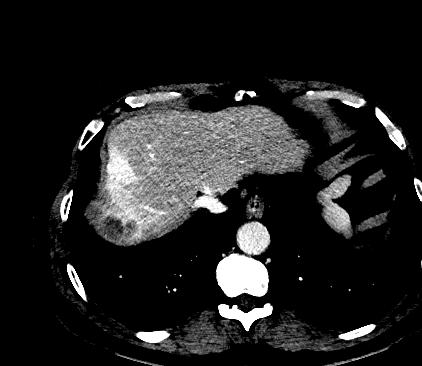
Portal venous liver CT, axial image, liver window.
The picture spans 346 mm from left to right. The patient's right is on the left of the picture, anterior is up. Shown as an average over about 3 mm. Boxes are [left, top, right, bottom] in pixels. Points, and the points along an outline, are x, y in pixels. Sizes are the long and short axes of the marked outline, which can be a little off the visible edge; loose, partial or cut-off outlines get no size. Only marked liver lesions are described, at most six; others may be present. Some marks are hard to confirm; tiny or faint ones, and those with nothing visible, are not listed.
Findings: There is a lobulated hypoattenuating lesion in the liver, subcapsular, measuring about 4.4 x 1.9 cm overall. Its attenuation is about 65 HU; the adjacent liver is about 120 HU. Its outline is notched, as when neighboring lesions touch. Its edge follows 89,206 97,206 100,209 103,217 114,217 123,221 132,222 134,225 133,231 129,234 123,235 116,239 111,239 106,237 100,231 100,224 98,221 91,221 87,219 85,215 85,210.
Conclusion: Lobulated hypoattenuating lesion in the liver, up to 4.4 cm here.